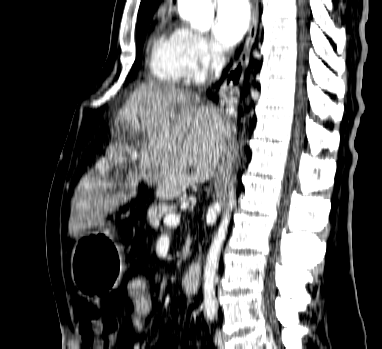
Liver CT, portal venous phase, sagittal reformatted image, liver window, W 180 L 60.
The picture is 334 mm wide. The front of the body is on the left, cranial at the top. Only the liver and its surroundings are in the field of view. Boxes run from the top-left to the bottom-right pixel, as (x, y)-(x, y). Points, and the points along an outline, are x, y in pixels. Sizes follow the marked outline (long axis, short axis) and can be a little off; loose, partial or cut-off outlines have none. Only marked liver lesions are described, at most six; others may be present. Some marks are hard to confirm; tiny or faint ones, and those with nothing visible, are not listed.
FINDINGS: This plane shows at least three marked areas, which belong to at least two liver lesions. (1a) Large hypoattenuating part, in the left hepatic lobe, abutting the liver capsule, at (122, 158). Only its margin lies in this plane. (1b) Poorly enhancing, hypoattenuating part in the left liver lobe, at (178, 107). This plane passes near its edge. (2) 9 x 7 mm hypoattenuating lesion in the liver, outline (187, 166) (192, 166) (192, 168) (194, 169) (191, 176) (189, 173) (187, 173) (186, 170). Lesion 2 is too small to characterize. Part 1a measures about 50 HU against about 80 HU in the liver around it. It enhances only in part, measuring from about 20 to 95 HU.
Summary: Multiple liver lesions. All are hypoattenuating to the liver.